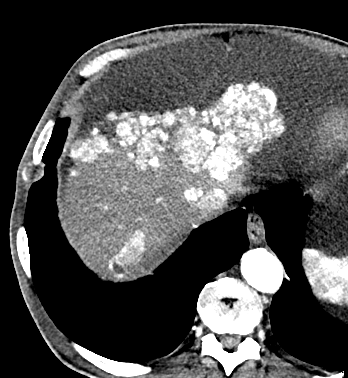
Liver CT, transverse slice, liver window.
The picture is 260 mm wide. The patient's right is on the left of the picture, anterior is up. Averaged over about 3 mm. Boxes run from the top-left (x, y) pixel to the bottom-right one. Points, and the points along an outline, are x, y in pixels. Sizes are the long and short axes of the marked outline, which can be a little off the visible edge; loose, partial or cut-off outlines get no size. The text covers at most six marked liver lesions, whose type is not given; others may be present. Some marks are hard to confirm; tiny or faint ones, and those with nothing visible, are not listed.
Findings: Three marked liver lesions are seen on this slice. (1) Hyperattenuating lesion, 161 x 61 mm overall, in the liver, outline 244,84 260,84 274,92 284,127 278,136 253,149 225,180 190,172 173,154 166,154 159,164 148,168 136,164 124,154 110,154 86,166 71,156 73,144 109,113 143,114 168,111 179,106 203,109 229,86. (2) 36 x 17 mm hyperattenuating lesion in the right hepatic lobe, toward the back, outline 136,233 143,233 146,236 146,247 144,251 131,268 124,271 115,271 111,267 112,257 125,243 133,241 134,235. (3) 11 x 9 mm hyperattenuating focal lesion in the liver, outline 189,189 197,189 200,192 199,198 196,200 190,200 187,197 187,191. Lesion 1's attenuation is about 90 HU; the adjacent liver is about 40 HU. Its attenuation is heterogeneous. It could be a cluster of lesions or two adjacent lesions that have merged.
Conclusion: Three liver lesions in both lobes, the largest 16.1 cm on this slice. All are hyperattenuating to the liver.